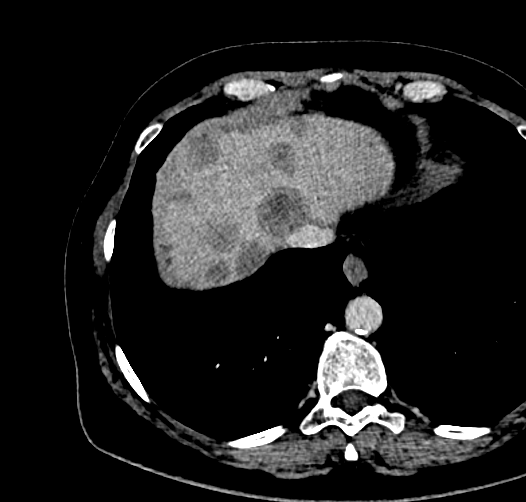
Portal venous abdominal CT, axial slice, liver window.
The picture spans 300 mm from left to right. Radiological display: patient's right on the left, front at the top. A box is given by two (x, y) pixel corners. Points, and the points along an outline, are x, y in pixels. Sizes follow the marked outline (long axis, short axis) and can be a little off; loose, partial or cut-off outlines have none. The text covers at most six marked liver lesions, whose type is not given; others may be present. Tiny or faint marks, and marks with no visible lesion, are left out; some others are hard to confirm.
Description: This slice shows at least four marked areas, which belong to at least two liver lesions. (1a) Hypoattenuating part in the liver, 7.2 x 3.3 cm overall, outline (279, 186) (293, 188) (305, 197) (309, 203) (307, 220) (284, 240) (267, 242) (264, 258) (250, 271) (232, 271) (221, 279) (208, 277) (206, 272) (212, 263) (227, 259) (210, 244) (209, 230) (212, 227) (233, 227) (242, 240) (264, 241) (257, 220) (258, 207) (263, 198). (1b) 2.0 x 1.7 cm hypoattenuating part in the liver, outline (277, 142) (287, 142) (294, 148) (296, 165) (291, 174) (285, 174) (274, 168) (268, 160) (268, 150). (2) Hypoattenuating lesion, in the liver, at (202, 151). This slice passes near its upper end. (1c) 1.2 x 1.1 cm rounded slightly hypoattenuating part in the left lobe, outline (294, 116) (303, 118) (307, 125) (304, 133) (300, 136) (292, 134) (289, 128) (289, 122). Part 1a's attenuation is about 60 HU; the adjacent liver is about 85 HU. Its outline is notched, as when neighboring lesions touch.
Conclusion: Multiple liver lesions, up to 7.2 cm here. All are hypoattenuating to the liver.